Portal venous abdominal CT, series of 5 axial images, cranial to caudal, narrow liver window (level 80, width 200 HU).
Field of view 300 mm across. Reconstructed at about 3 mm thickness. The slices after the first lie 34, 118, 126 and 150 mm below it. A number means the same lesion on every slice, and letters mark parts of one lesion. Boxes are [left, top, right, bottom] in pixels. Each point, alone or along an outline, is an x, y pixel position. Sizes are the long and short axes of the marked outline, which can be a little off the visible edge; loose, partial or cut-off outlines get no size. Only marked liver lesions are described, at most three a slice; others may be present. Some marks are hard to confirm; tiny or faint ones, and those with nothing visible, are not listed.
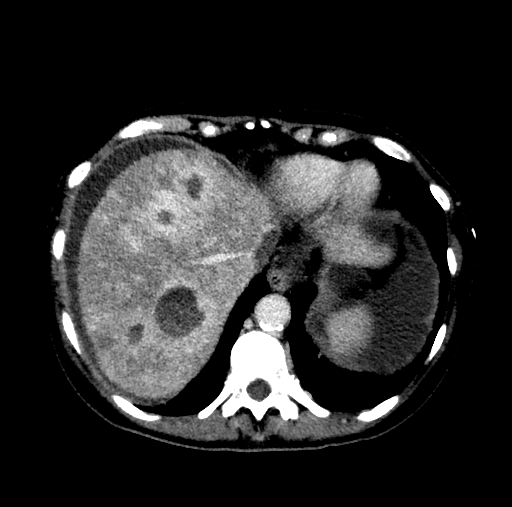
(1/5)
This slice shows at least six marked liver lesions. (1) Round hypoattenuating lesion, 3.0 x 2.9 cm, mainly in the right lobe, within [155, 287, 203, 336]. (2) Hypoattenuating mass lesion in the liver, at (136, 187). (3) Hypoattenuating, poorly enhancing focal lesion in the liver, at (194, 185). Lesion 1 is hypoattenuating to the liver parenchyma by about 70 HU (35 versus 105 HU). Its margin is well defined.
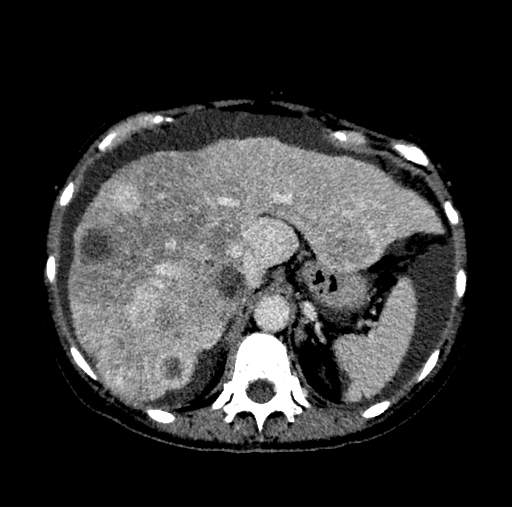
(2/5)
At least five marked liver lesions are seen on this slice. (4) Hypoattenuating lesion in the right lobe, at (97, 247). (5) Mildly hypoattenuating focal lesion, in the liver, at (347, 251). (6) 2.2 x 1.9 cm poorly enhancing, hypoattenuating lesion in the liver, within [212, 262, 245, 299].
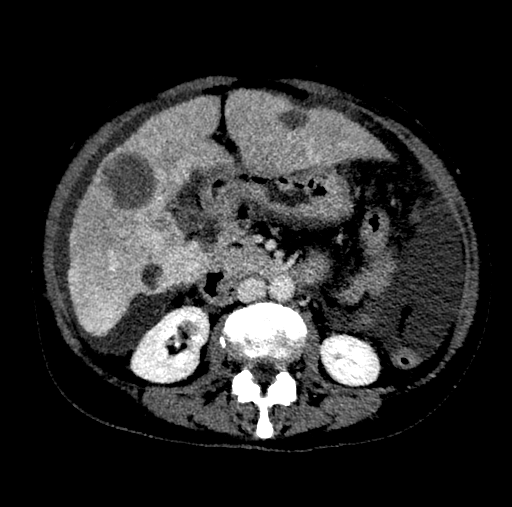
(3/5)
This slice shows four marked liver lesions. (7) 3.5 x 3.1 cm poorly enhancing, hypoattenuating lesion mostly in the right hepatic lobe, within [101, 153, 155, 208]. (8) 1.6 x 1.2 cm oval hypoattenuating focal lesion in the left liver lobe, within [279, 109, 306, 129]. (9) Round hypoattenuating lesion, 1.4 x 1.2 cm, in the right liver lobe, within [142, 264, 161, 286]. Lesion 7 is hypoattenuating to the liver parenchyma by about 50 HU (40 versus 90 HU).
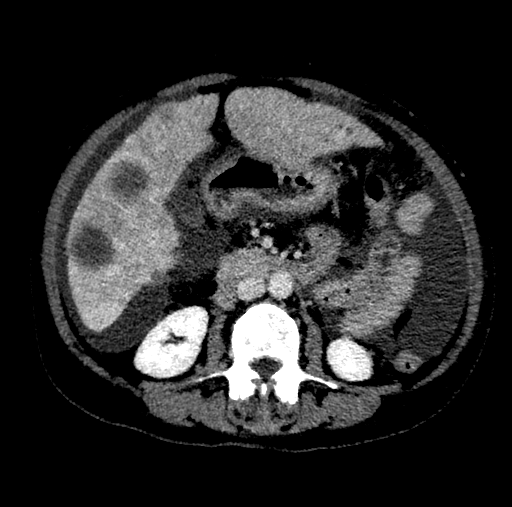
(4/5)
This slice shows three marked liver lesions. (10) Rounded poorly enhancing, hypoattenuating focal lesion, 2.8 x 2.5 cm, in the right hepatic lobe, within [70, 224, 115, 268]. (7) 2.4 x 2.3 cm hypoattenuating, poorly enhancing lesion mostly in the right hepatic lobe, within [110, 161, 148, 201]. (11) Hypoattenuating lesion, in the liver, at (166, 115). It is larger on the slices below. Lesion 10's attenuation is about 35 HU; the adjacent liver is about 100 HU.
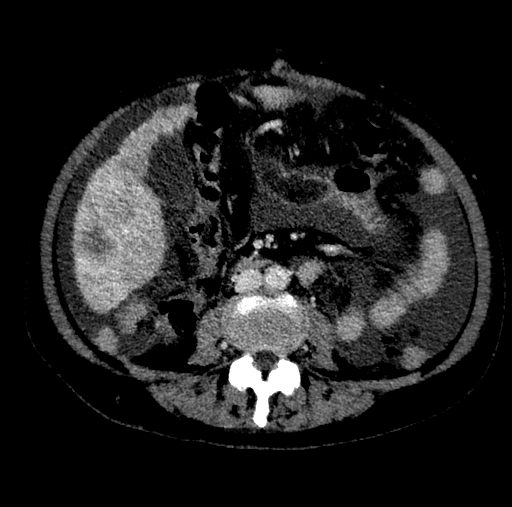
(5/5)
(10) Rounded hypoattenuating, poorly enhancing lesion in the right lobe. This slice passes near its lower end. Its attenuation is about 55 HU; the adjacent liver is about 105 HU. Position: (94, 242).
IMPRESSION: The scan holds more than 15 marked liver lesions in both lobes.